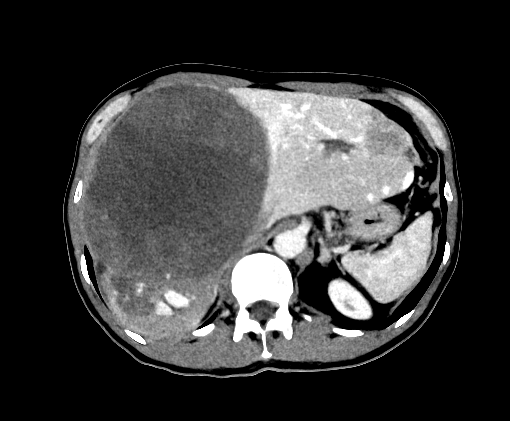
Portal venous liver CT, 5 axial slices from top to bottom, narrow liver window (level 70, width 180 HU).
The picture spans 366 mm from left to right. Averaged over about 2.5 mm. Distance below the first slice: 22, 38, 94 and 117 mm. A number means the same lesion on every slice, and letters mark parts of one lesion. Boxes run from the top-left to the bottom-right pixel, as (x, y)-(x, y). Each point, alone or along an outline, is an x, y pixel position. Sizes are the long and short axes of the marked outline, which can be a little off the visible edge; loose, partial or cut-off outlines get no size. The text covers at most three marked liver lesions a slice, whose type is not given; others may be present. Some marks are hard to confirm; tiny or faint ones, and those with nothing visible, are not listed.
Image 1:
Three marked liver lesions are seen on this slice. (1) 170 x 128 mm ovoid hypoattenuating, poorly enhancing lesion in the liver, within (83, 85)-(268, 321). (2) 39 x 27 mm hypoattenuating lesion in the left lobe, within (365, 118)-(412, 158). (3) Hypoattenuating, poorly enhancing focal lesion in the left liver lobe, at (334, 145). Lesion 1 is hypoattenuating to the liver parenchyma by about 45 HU (40 versus 85 HU).
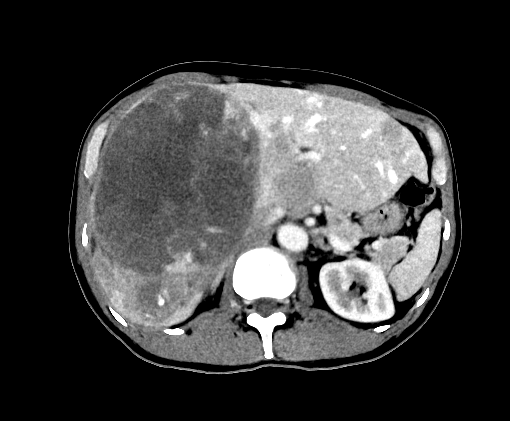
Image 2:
Four marked liver lesions are seen on this slice. (1) Large poorly enhancing, hypoattenuating lesion in the liver, at (179, 178). (4) Hypoattenuating mass, 32 x 32 mm, mostly in the left hepatic lobe, within (273, 167)-(315, 209). (5) Hypoattenuating lesion in the left liver lobe, at (281, 143). It is larger on the slices below. Lesion 1 measures about 45 HU against about 90 HU in the liver around it.
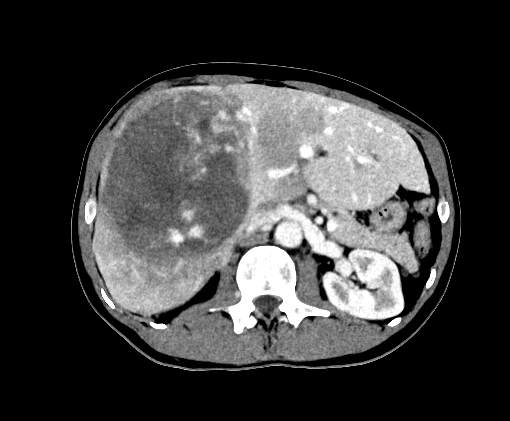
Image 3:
This slice shows at least two marked liver lesions. (1) 133 x 107 mm hypoattenuating, poorly enhancing lesion in the liver, within (103, 92)-(249, 268). (5) Hypoattenuating mass lesion, 56 x 39 mm, in the left liver lobe, within (257, 102)-(323, 167). Lesion 1's attenuation is about 50 HU; the adjacent liver is about 90 HU.
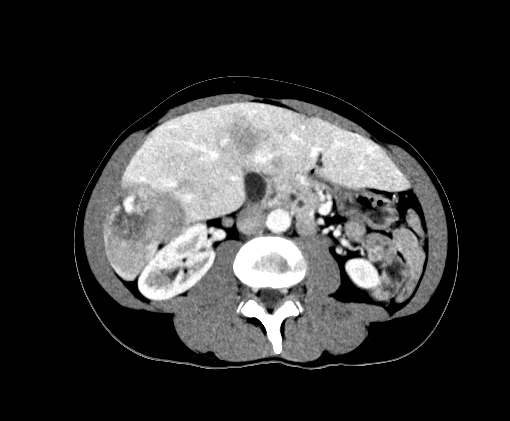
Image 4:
At least two marked liver lesions are seen on this slice. (6) 58 x 43 mm oval mass with heterogeneous contrast enhancement in the right lobe, within (106, 184)-(186, 242). (7) Hypoattenuating lesion, mostly in the left hepatic lobe, at (247, 137). It is larger on the slices below. Lesion 6 ranges from about 50 to 115 HU.
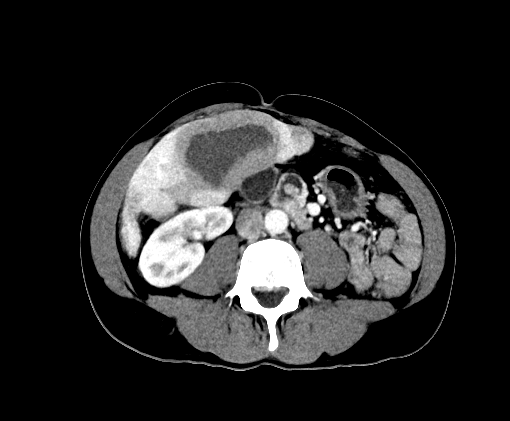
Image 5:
(7) A large hypoattenuating lesion is seen in the liver. Position: (211, 153).
Impression: Seven marked liver lesions are seen on these slices in both lobes.